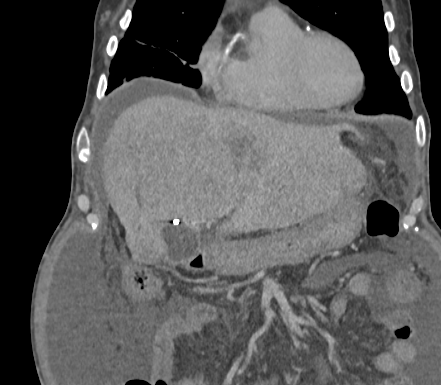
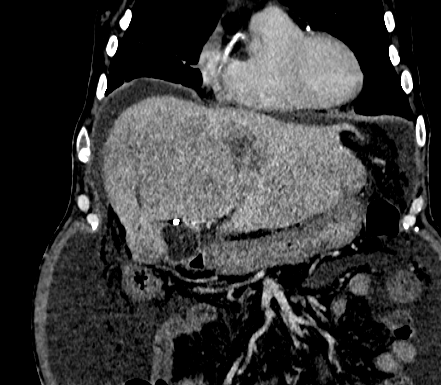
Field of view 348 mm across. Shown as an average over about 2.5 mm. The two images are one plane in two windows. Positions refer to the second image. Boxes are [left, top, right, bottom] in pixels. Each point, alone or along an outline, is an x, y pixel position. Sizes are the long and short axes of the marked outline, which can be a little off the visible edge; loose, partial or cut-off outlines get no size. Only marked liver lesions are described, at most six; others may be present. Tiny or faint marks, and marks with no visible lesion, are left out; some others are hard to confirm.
CT of the liver, coronal reconstruction, soft-tissue window, then liver window.
Description: This plane shows a large heterogeneous mass lesion in the liver. It may consist of adjoining lesions. It lies at (181, 157).
IMPRESSION: Large heterogeneous mass lesion in the liver on this plane.